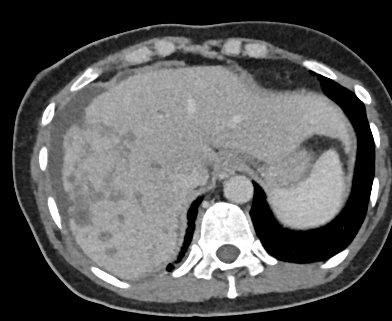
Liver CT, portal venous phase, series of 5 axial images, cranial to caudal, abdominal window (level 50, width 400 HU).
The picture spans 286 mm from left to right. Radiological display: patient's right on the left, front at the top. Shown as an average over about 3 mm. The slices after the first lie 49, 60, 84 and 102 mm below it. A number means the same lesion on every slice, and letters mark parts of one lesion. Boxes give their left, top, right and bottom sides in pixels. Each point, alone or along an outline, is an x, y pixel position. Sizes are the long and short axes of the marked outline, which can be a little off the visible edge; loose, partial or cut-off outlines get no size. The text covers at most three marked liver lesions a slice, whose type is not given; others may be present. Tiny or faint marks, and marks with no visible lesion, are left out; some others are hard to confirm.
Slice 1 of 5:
There are at least eight marked areas on this slice; they are parts of at least five liver lesions. (1a) Large hypoattenuating part in the right hepatic lobe, at (81, 177). (1b) Hypoattenuating part, in the right hepatic lobe, at (121, 144). (2) Hypoattenuating focal lesion, 8 mm, in the right hepatic lobe, toward the back, within left=106, top=247, right=116, bottom=256. Lesion 2 is too small to characterize. Part 1a measures about 65 HU against about 100 HU in the liver around it. It enhances only in part, measuring from about 30 to 105 HU.
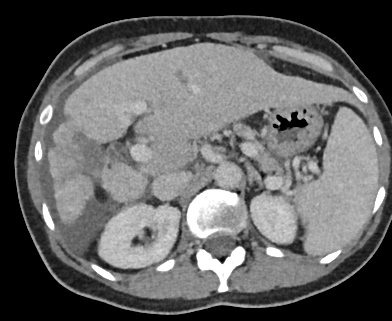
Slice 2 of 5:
Two focal liver lesions are marked on this slice. (1) Lesion, in the right hepatic lobe, at (68, 164). (3) Hypoattenuating lesion, 8 by 4 mm, in the left liver lobe, outline (178, 71) (181, 72) (181, 77) (184, 79) (183, 80) (177, 75). At this size, lesion 3 is too small to characterize.
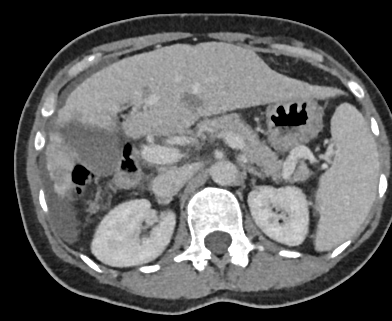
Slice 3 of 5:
Three focal liver lesions are marked on this slice. (1) Mildly hypoattenuating mass, in the right hepatic lobe, subcapsular, at (58, 167). This slice passes near its lower end. (4) Oval hypoattenuating, poorly enhancing lesion, 17 by 13 mm, in the liver, within left=181, top=93, right=203, bottom=111. (5) 8 by 6 mm hypoattenuating focal lesion in the liver, within left=143, top=87, right=150, bottom=97. At this size, lesion 5 is too small to characterize. Lesion 1 measures about 85 HU against about 100 HU in the liver around it.
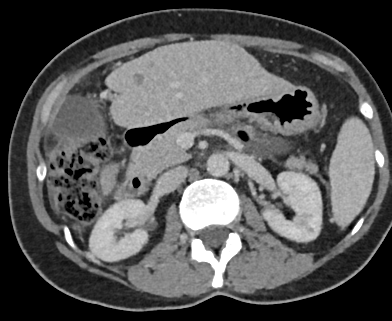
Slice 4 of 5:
(6) A hypoattenuating lesion is seen in the liver; it measures about 8 mm on this slice. It lies within left=134, top=74, right=143, bottom=84.
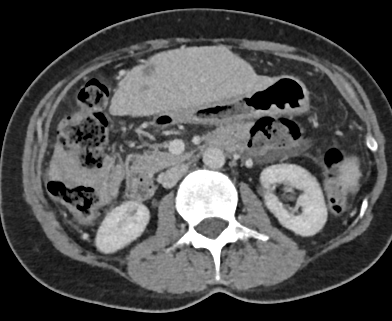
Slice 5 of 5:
(7) There is a poorly enhancing, hypoattenuating lesion in the liver, measuring about 11 by 9 mm. Its attenuation is about 45 HU; the adjacent liver is about 100 HU. It is well defined. Its bounding box is left=142, top=64, right=154, bottom=76.
Conclusion: The scan holds more than 15 marked liver lesions.